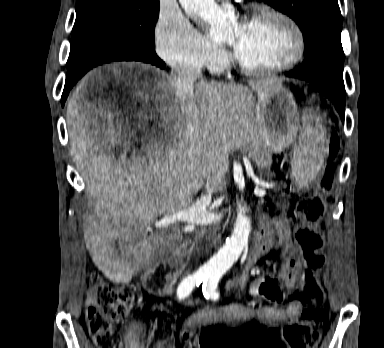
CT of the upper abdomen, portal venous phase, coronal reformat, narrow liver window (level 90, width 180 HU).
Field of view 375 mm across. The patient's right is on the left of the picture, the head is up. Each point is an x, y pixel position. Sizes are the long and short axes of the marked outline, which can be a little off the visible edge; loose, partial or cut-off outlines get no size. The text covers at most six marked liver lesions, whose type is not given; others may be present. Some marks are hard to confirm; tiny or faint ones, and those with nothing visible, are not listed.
Two marked liver lesions are seen on this plane. (1) Large hypoattenuating mass mostly in the right hepatic lobe, subcapsular, at (134, 115). (2) 4.9 x 3.4 cm hypoattenuating mass lesion in the left lobe, at (280, 119). Lesion 1 measures about 60 HU against about 100 HU in the liver around it. It enhances only in part, measuring from about 30 to 85 HU.